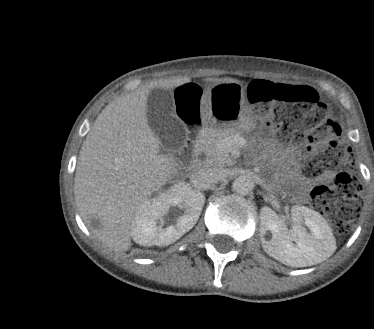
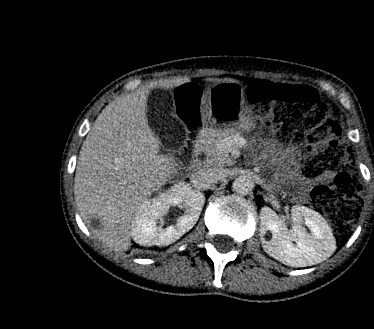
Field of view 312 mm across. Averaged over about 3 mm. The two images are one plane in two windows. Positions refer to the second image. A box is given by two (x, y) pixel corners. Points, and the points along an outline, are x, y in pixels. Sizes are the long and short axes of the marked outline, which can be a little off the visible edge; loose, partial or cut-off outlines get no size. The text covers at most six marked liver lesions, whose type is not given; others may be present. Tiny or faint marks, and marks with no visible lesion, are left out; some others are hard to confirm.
CT abdomen, axial slice, shown in an abdominal window and a narrow liver window.
Description: This slice shows a hypoattenuating lesion in the right hepatic lobe, posteriorly. This slice passes near its lower end. Its attenuation is about 40 HU; the adjacent liver is about 90 HU. It lies at (94, 224).
IMPRESSION: Hypoattenuating lesion in the right hepatic lobe.